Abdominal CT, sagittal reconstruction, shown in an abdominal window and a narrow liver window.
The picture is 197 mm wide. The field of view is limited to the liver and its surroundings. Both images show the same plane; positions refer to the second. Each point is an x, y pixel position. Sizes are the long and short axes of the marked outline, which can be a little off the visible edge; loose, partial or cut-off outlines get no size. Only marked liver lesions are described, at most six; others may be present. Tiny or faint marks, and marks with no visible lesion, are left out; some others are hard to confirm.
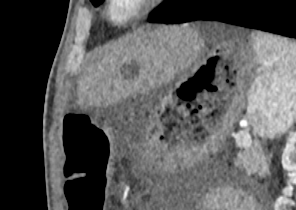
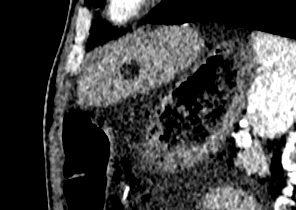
{"findings": "There is a round hypoattenuating focal lesion in the liver, measuring about 1.5 x 1.3 cm.", "appearance": "Its attenuation is about 5 HU; the adjacent liver is about 65 HU. It is well defined.", "impression": "Round hypoattenuating focal lesion in the liver, 1.5 cm on this plane."}